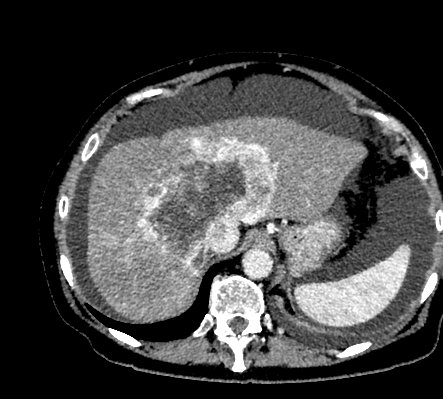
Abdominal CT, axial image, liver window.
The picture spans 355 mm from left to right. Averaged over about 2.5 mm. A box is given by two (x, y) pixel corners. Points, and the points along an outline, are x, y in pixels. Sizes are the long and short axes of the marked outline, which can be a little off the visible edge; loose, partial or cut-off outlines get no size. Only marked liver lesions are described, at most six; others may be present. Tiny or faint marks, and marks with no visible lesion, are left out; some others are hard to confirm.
This slice shows two marked liver lesions. (1) Large lobulated heterogeneous lesion in the liver, at (182, 216). (2) 12 by 12 mm rounded hypoattenuating focal lesion in the liver, outline (198, 254) (202, 254) (206, 258) (207, 262) (203, 268) (197, 268) (193, 265) (193, 259). Lesion 1's attenuation is heterogeneous, from about 15 to 115 HU. It may consist of adjoining lesions.